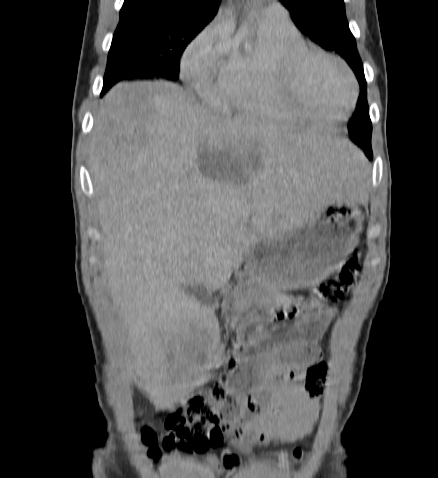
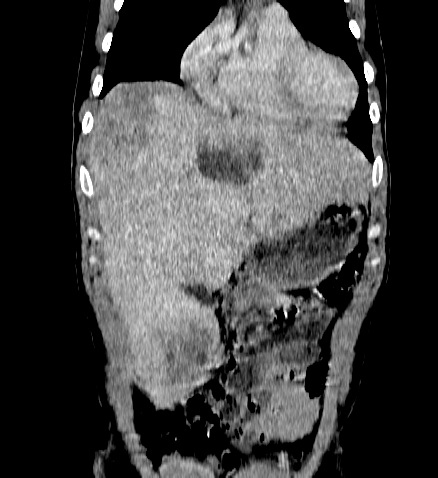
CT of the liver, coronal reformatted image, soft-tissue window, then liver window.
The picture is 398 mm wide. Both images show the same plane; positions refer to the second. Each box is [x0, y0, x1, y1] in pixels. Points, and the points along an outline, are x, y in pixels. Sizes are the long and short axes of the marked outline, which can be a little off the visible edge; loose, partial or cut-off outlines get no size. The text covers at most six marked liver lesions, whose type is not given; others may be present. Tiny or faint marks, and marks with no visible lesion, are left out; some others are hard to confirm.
Description: Four marked liver lesions are seen on this plane. (1) 64 x 55 mm hypoattenuating mass in the left lobe, outline 219,130 231,130 232,132 238,132 239,134 257,134 257,136 262,139 264,145 263,169 256,173 247,184 238,186 237,184 226,184 225,182 213,182 201,173 197,158 198,145 205,134 212,134 213,132 218,132. (2) Large lobulated slightly hypoattenuating mass mostly in the right hepatic lobe, at (135, 109). (3) Large lobulated hypoattenuating lesion, in the liver, at (181, 353). (4) Faintly hypoattenuating lesion, in the left liver lobe, at (276, 217). This plane passes near its edge. Lesion 1's attenuation is about 45 HU; the adjacent liver is about 80 HU.
IMPRESSION: Four liver lesions in both lobes on this plane. All are hypoattenuating to the liver.